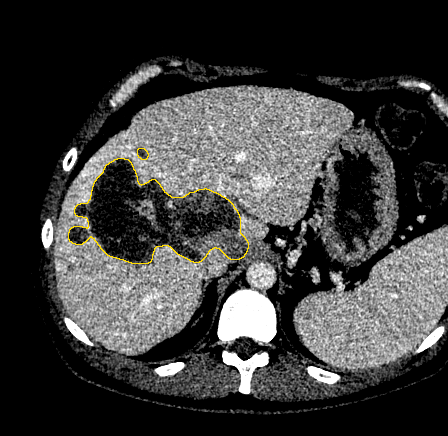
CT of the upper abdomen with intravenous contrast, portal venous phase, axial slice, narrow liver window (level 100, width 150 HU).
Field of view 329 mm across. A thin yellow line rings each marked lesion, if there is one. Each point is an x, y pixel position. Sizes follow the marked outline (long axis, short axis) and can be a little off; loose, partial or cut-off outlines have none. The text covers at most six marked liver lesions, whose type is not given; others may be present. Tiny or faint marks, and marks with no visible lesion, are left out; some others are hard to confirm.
This slice shows two marked liver lesions. (1) Lobulated hypoattenuating lesion, 13.2 x 7.2 cm overall, in the liver, at (128, 221). (2) 0.8 x 0.6 cm hypoattenuating lesion in the liver, at (142, 153). Lesion 2 is too small to characterize. Lesion 1's attenuation is about 40 HU; the adjacent liver is about 120 HU. It is partially enhancing. Its outline is notched, as when neighboring lesions touch. Its margin is well defined.